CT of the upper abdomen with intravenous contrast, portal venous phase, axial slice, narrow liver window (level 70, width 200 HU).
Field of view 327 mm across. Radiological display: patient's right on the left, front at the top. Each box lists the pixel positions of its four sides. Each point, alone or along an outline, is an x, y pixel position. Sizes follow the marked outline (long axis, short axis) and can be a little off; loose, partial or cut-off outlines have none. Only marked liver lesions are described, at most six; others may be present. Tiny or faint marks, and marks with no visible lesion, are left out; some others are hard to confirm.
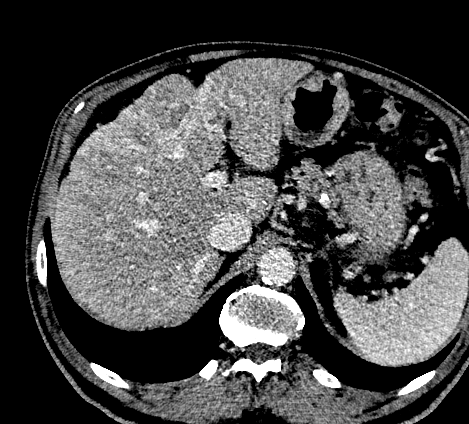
There is a faintly hypoattenuating mass in the liver, subcapsular, measuring about 57 x 30 mm. Its attenuation is about 85 HU; the adjacent liver is about 100 HU. Outline: (171, 75) (179, 75) (190, 83) (194, 91) (193, 103) (176, 127) (160, 131) (153, 144) (149, 146) (141, 145) (126, 132) (125, 125) (128, 121) (140, 119) (145, 115) (145, 107) (151, 89) (159, 81).